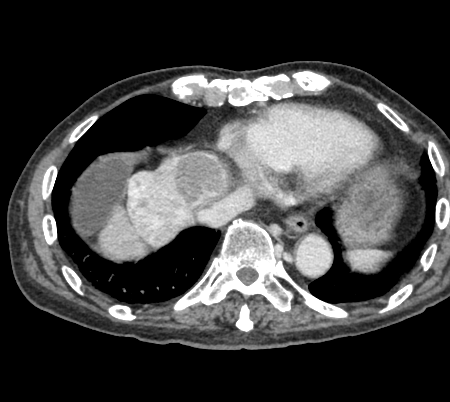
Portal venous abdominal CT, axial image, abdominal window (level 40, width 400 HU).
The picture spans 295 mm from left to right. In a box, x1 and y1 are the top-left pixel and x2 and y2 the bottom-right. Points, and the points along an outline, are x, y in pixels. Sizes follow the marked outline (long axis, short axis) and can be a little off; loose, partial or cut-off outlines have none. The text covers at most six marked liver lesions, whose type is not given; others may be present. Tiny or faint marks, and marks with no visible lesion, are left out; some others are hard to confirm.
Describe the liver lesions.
Lesion mostly in the right hepatic lobe, abutting the liver capsule, about 7.2 x 4.2 cm.
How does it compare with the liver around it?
It shows heterogeneous contrast enhancement, from about 75 to 180 HU.
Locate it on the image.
Location on the image: x1=129 y1=154 x2=223 y2=247.